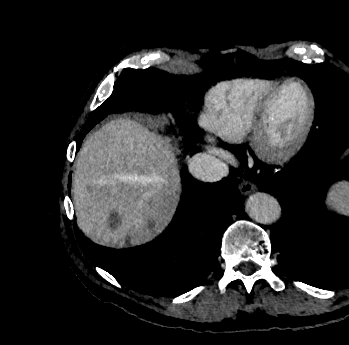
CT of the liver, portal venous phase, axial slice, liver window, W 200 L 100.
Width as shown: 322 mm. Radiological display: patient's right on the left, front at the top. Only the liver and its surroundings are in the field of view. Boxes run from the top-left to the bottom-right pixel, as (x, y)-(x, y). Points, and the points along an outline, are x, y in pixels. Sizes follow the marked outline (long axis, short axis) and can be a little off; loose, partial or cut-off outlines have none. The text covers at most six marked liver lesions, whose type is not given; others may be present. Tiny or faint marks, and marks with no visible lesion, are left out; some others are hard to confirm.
At least two marked liver lesions are seen on this slice. (1) Hypoattenuating lesion, 1.7 x 1.4 cm, in the right liver lobe, toward the back, outline (113, 211) (119, 215) (121, 221) (118, 227) (115, 229) (111, 229) (107, 224) (107, 217). (2) Hypoattenuating focal lesion, 0.8 cm, in the right lobe, toward the back, outline (148, 221) (152, 221) (154, 223) (154, 226) (152, 228) (148, 227) (147, 225). Lesion 1 is hypoattenuating to the liver parenchyma by about 40 HU (65 versus 105 HU).